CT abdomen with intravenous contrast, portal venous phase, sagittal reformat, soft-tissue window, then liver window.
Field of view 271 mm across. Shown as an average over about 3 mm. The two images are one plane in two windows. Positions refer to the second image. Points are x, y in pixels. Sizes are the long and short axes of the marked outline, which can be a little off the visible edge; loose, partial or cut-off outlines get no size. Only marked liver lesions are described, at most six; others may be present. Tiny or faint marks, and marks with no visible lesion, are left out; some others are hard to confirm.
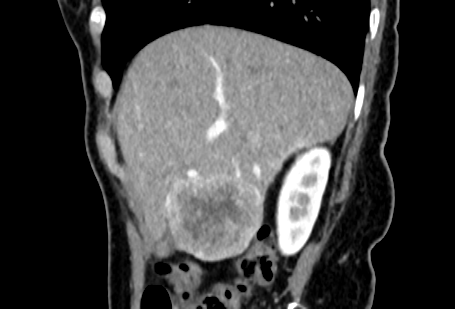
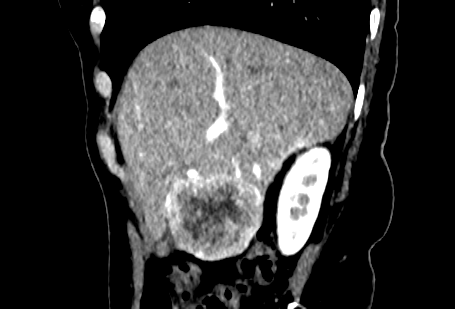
{"findings": "A heterogeneously enhancing mass lesion is seen in the right hepatic lobe; it measures about 58 by 52 mm on this plane.", "appearance": "It enhances only in part, measuring from about 35 to 130 HU.", "impression": "Heterogeneously enhancing mass lesion in the right hepatic lobe, 5.8 cm on this plane."}